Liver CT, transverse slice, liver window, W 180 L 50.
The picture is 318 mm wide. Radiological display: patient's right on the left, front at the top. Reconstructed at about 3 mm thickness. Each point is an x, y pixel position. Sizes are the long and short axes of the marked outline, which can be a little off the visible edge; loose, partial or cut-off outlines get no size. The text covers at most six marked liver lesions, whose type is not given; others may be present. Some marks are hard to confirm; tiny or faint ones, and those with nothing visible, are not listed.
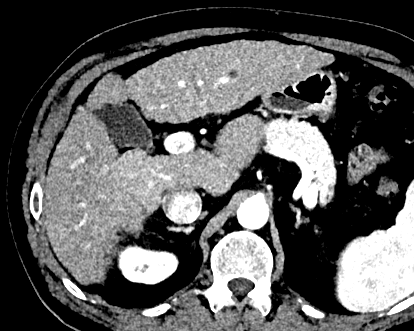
{"findings": "There is a hypoattenuating focal lesion in the left liver lobe, measuring about 0.5 cm. It is too small to characterize.", "position": "It lies at (232, 74).", "impression": "Hypoattenuating focal lesion in the left liver lobe, up to 5 mm here."}